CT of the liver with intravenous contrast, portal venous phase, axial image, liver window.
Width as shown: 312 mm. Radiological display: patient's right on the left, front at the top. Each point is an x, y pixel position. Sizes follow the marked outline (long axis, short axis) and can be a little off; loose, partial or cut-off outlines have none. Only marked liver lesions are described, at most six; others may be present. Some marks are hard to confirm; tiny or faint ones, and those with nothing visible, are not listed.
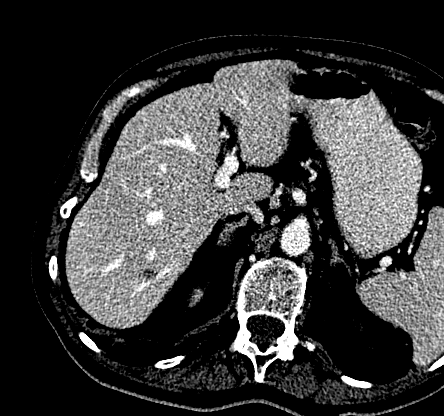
Description: A hypoattenuating focal lesion is seen in the right liver lobe; it measures about 0.9 x 0.7 cm on this slice. At this size it is too small to characterize. Location on the image: (147, 273).
Conclusion: Hypoattenuating focal lesion, 9 mm, in the right liver lobe.